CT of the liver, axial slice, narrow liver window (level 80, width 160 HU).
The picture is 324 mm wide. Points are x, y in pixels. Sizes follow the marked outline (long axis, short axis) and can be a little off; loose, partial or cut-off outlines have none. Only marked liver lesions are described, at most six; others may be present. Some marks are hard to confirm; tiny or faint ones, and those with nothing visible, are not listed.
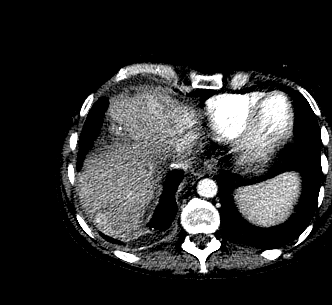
- Findings: There is a hyperattenuating focal lesion in the right liver lobe, toward the back.
- Appearance: Its attenuation is about 100 HU; the adjacent liver is about 80 HU.
- Position: (101, 218).
- Impression: Hyperattenuating focal lesion in the right liver lobe on this slice.